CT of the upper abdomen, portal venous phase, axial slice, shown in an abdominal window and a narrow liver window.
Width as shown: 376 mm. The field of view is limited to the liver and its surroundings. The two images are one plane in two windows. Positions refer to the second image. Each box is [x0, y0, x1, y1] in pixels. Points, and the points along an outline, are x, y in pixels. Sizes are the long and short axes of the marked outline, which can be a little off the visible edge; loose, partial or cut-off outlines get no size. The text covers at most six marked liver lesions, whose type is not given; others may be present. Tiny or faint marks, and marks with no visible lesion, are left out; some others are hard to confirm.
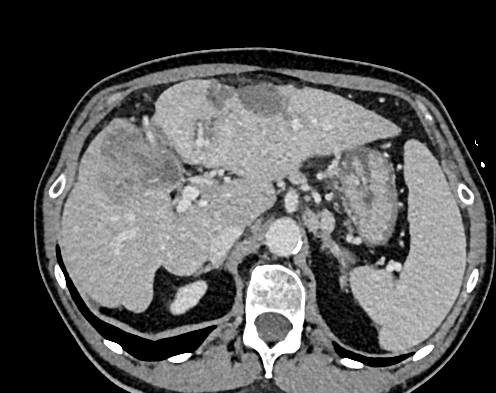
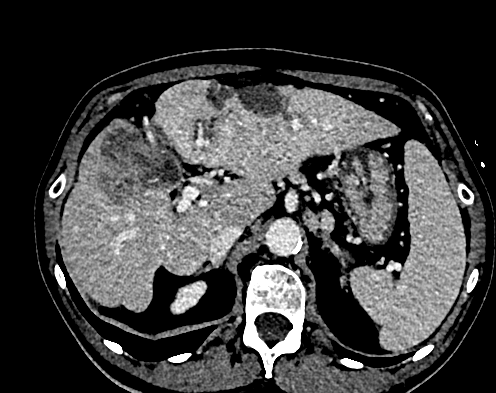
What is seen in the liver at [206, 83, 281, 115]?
Lobulated hypoattenuating, poorly enhancing mass lesion in the left lobe, subcapsular, about 58 by 24 mm overall. Its attenuation is about 45 HU; the adjacent liver is about 105 HU. Its outline is notched, as when neighboring lesions touch. It is well circumscribed.
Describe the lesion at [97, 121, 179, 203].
Hypoattenuating mass lesion mainly in the right lobe, about 69 by 54 mm. It measures about 65 HU against about 100 HU in the liver around it. It is partially enhancing, ranging from about 30 to 95 HU.